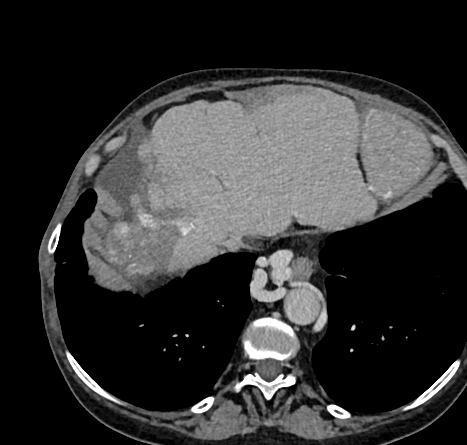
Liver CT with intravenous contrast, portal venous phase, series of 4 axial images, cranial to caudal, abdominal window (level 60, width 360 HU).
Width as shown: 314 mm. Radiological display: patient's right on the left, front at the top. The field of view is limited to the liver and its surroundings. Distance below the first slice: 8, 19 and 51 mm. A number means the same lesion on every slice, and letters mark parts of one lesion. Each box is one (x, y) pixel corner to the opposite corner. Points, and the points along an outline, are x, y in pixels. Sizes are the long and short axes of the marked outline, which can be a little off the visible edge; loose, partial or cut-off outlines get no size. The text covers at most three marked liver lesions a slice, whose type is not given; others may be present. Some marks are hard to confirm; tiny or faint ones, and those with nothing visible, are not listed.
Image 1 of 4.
(1) This slice shows a hypoattenuating lesion in the right hepatic lobe. It is hypoattenuating to the liver parenchyma by about 25 HU (55 versus 80 HU). It lies at (154, 249).
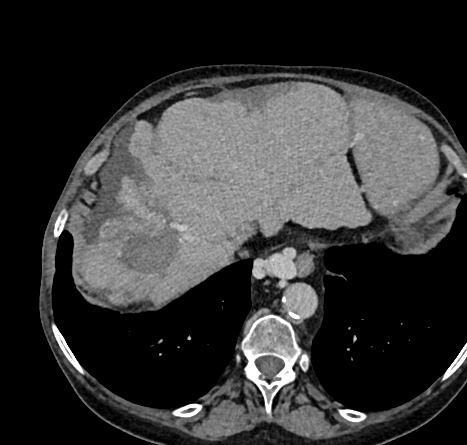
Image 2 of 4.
(1) There is a hypoattenuating, poorly enhancing lesion in the right hepatic lobe. It measures about 50 HU against about 80 HU in the liver around it. Location on the image: (146, 252).
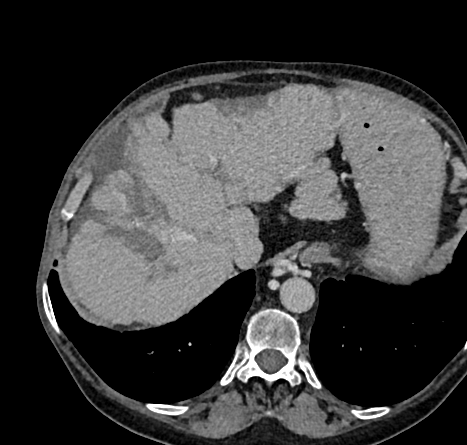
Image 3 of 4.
At least two marked liver lesions are seen on this slice. (1) Hypoattenuating, poorly enhancing lesion in the right lobe, 41 by 17 mm overall, outline 113,227 118,227 124,231 141,230 147,232 163,245 163,254 154,261 146,260 141,254 135,252 126,243 122,236 113,236 109,234 108,230. (2) Hypoattenuating focal lesion in the right lobe, at (169, 268). Lesion 1 is hypoattenuating to the liver parenchyma by about 45 HU (40 versus 85 HU). It could be a cluster of lesions or two adjacent lesions that have merged.
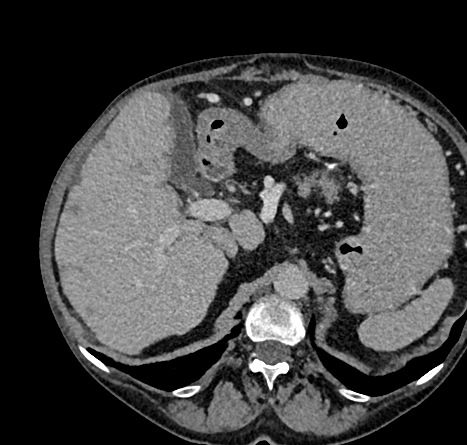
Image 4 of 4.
(3) Hypoattenuating lesion in the right lobe, posteriorly, about 3 mm. At this size it is too small to characterize. It lies within (87, 309) to (91, 312).
Conclusion: Three marked liver lesions are seen on these slices in the right lobe.